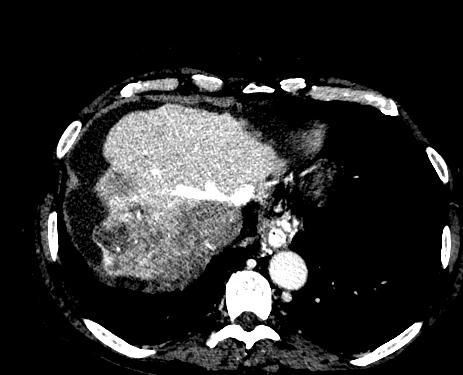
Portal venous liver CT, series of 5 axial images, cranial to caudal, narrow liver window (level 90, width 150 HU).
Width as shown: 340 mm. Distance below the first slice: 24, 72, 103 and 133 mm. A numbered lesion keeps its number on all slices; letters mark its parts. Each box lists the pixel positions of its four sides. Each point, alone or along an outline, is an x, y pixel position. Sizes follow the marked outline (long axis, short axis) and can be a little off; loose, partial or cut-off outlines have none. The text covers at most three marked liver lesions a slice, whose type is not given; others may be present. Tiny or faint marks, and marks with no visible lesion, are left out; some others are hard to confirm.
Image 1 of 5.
This slice shows two marked liver lesions. (1) Large hypoattenuating lesion mostly in the right hepatic lobe, at (151, 243). (2) Oval hypoattenuating focal lesion in the right liver lobe, at (115, 184). This slice passes near its upper end. Lesion 1 is hypoattenuating to the liver parenchyma by about 25 HU (90 versus 115 HU). It enhances unevenly, from about 60 to 120 HU.
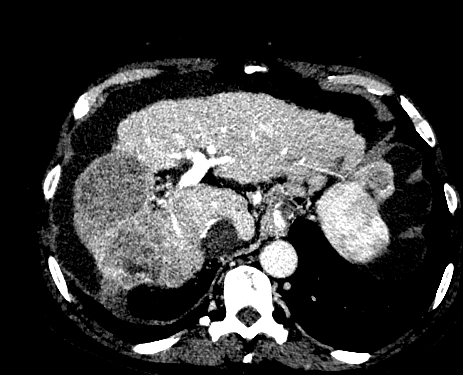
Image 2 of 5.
Two focal liver lesions are marked on this slice. (2) Rounded hypoattenuating mass, 5.9 x 4.9 cm, in the right lobe, within left=76, top=155, right=146, bottom=226. (1) Round hypoattenuating lesion, 4.2 x 3.7 cm, in the right hepatic lobe, within left=111, top=231, right=164, bottom=277. Lesion 2 is hypoattenuating to the liver parenchyma by about 25 HU (85 versus 110 HU).
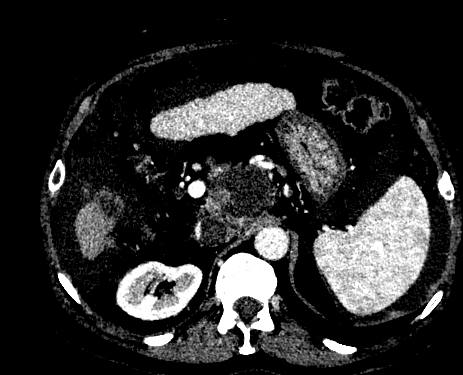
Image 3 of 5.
(3) A hypoattenuating, poorly enhancing focal lesion is seen in the right lobe. It measures about 35 HU against about 110 HU in the liver around it. Location on the image: (108, 206).
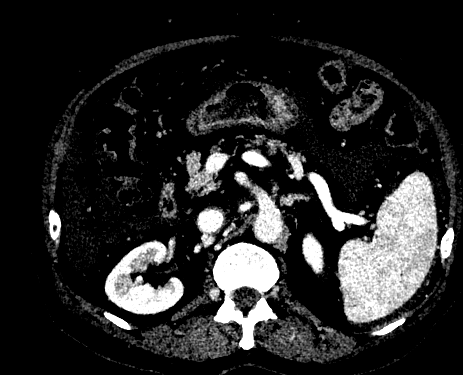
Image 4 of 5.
No focal liver lesion is marked on this slice.
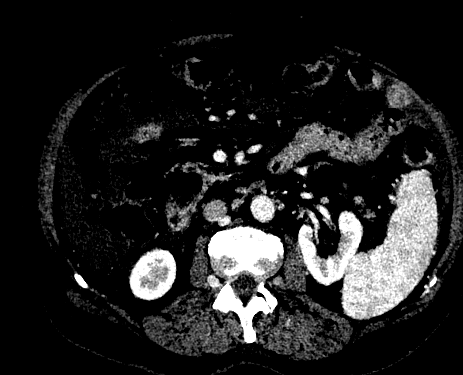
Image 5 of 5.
No liver lesion is outlined on this slice.
IMPRESSION: These slices show three marked liver lesions in the right lobe.